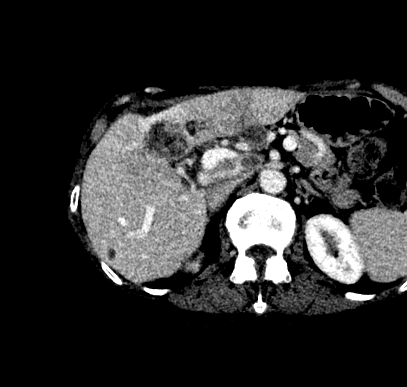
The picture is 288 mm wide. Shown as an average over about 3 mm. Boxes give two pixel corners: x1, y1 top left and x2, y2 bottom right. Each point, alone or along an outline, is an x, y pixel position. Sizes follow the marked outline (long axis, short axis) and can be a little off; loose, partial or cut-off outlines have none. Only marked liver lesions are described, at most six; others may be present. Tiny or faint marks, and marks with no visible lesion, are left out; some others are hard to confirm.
CT of the upper abdomen with intravenous contrast, portal venous phase, axial slice, liver window.
On this image: This slice shows three marked liver lesions. (1) 32 by 27 mm rounded hypoattenuating lesion mostly in the right hepatic lobe, outline 162,121 175,125 177,130 185,137 188,144 184,155 173,163 166,158 149,151 145,146 146,137 151,126 157,122. (2) Hypoattenuating, poorly enhancing lesion, in the liver, at (250, 133). (3) Hypoattenuating focal lesion, 7 mm, in the right liver lobe, posteriorly, outline 110,249 115,252 115,255 112,258 108,256 108,251. At this size, lesion 3 is too small to characterize. Lesion 1 measures about 65 HU against about 130 HU in the liver around it. It is partially enhancing, ranging from about 35 to 100 HU.
Summary: Three liver lesions, the largest 3.2 cm on this slice. All are hypoattenuating to the liver.